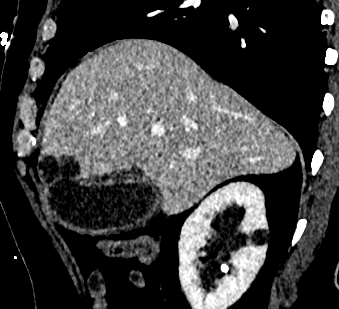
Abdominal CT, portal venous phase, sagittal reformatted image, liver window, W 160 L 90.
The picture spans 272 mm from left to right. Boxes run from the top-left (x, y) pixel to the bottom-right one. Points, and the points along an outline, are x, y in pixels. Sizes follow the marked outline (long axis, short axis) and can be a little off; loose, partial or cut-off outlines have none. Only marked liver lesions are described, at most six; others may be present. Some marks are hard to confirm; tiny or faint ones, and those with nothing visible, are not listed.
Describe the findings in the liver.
Hypoattenuating lesion in the liver.
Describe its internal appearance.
It measures about 20 HU against about 95 HU in the liver around it.
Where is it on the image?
It lies at (64, 174).